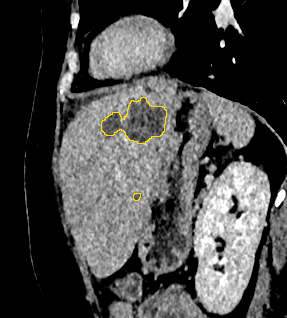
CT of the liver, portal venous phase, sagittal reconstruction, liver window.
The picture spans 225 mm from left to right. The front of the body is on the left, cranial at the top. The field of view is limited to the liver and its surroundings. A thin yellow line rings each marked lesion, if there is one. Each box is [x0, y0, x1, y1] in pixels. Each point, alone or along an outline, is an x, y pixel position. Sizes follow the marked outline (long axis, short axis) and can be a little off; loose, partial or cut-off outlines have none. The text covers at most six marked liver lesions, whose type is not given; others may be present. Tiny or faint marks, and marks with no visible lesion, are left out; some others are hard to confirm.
Two marked liver lesions are seen on this plane. (1) Lobulated poorly enhancing, hypoattenuating mass in the liver, 52 x 34 mm overall, at (143, 121). (2) 5 mm hypoattenuating lesion in the liver, at (136, 196). Lesion 2 is too small to characterize. Lesion 1 measures about 45 HU against about 85 HU in the liver around it. It may consist of adjoining lesions.